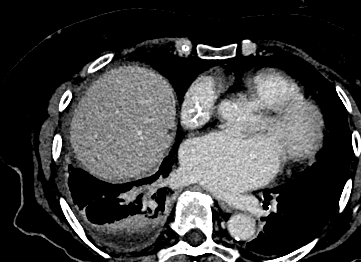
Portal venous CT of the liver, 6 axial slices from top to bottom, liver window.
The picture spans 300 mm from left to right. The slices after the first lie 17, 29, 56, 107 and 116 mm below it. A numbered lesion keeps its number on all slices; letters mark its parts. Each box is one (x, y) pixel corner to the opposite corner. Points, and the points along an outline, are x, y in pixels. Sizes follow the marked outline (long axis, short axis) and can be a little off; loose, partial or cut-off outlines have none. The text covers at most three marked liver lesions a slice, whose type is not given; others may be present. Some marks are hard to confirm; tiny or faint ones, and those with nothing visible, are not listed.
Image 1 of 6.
(1) Hypoattenuating lesion in the liver, about 4 mm. It is too small to characterize. Its bounding box is (168, 129) to (172, 133).
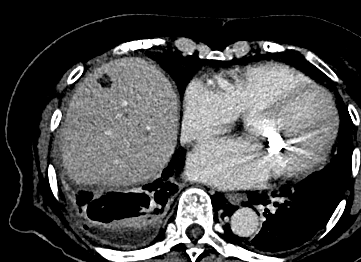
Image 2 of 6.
(2) There is a hypoattenuating focal lesion in the liver, measuring about 12 by 11 mm. Its attenuation is about 15 HU; the adjacent liver is about 85 HU. It is well circumscribed. Its bounding box is (98, 74) to (111, 86).
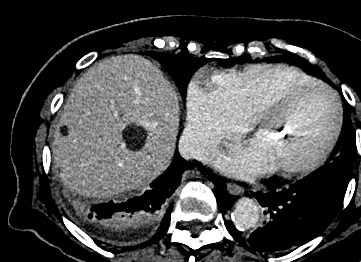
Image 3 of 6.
This slice shows at least two marked liver lesions. (3) Hypoattenuating lesion, 23 by 20 mm, in the liver, within (123, 124) to (146, 150). (4) Hypoattenuating lesion, 9 by 7 mm, in the right hepatic lobe, within (60, 126) to (68, 135). Lesion 4 is too small to characterize. Lesion 3 measures about 15 HU against about 90 HU in the liver around it. It is well circumscribed.
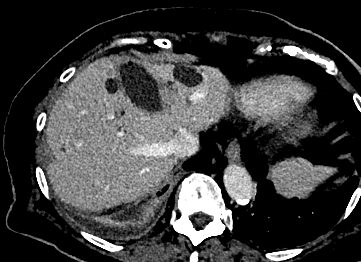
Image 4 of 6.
There are at least three marked areas on this slice; they are parts of at least two liver lesions. (5a) Ovoid hypoattenuating part, 50 by 27 mm, in the liver, within (121, 62) to (162, 114). (6) 25 by 18 mm ovoid hypoattenuating focal lesion in the left lobe, within (174, 63) to (201, 86). (5b) 13 by 12 mm rounded hypoattenuating part in the liver, within (106, 79) to (119, 92). Part 5a is hypoattenuating to the liver parenchyma by about 70 HU (15 versus 85 HU). It is well defined.
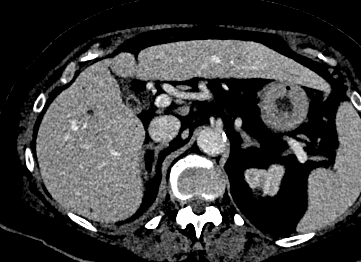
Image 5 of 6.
(7) Hypoattenuating lesion in the right hepatic lobe, about 5 mm. Its bounding box is (87, 109) to (93, 114).
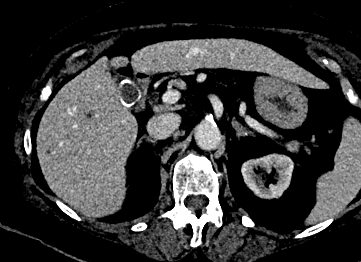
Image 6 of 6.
(7) There is a hypoattenuating focal lesion in the right lobe, measuring about 6 by 4 mm. Location on the image: (87, 112) to (92, 117).
Impression: Seven marked liver lesions are seen on these slices in both lobes. The largest has a longest axial diameter of 50 mm over all slices, spans 32 mm from top to bottom and holds about 18 mL.